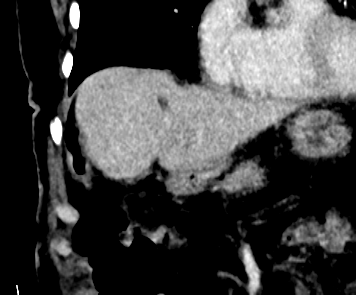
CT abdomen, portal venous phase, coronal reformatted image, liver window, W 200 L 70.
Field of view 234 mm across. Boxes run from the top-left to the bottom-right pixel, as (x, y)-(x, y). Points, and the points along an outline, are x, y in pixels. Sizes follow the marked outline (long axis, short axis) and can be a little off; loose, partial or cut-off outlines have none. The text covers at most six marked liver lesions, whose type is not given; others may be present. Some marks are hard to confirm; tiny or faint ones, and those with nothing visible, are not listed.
- Findings: An oval hypoattenuating lesion is seen in the liver; it measures about 1.0 x 0.7 cm on this plane.
- Appearance: Its attenuation is about 40 HU; the adjacent liver is about 100 HU. Its margin is well defined.
- Position: It lies within (158, 96)-(167, 110).
- Impression: Oval hypoattenuating lesion, 1.0 cm, in the liver.